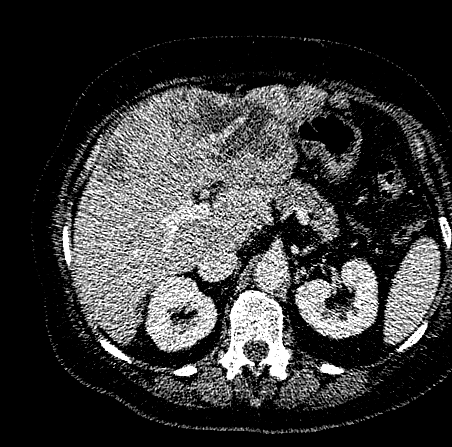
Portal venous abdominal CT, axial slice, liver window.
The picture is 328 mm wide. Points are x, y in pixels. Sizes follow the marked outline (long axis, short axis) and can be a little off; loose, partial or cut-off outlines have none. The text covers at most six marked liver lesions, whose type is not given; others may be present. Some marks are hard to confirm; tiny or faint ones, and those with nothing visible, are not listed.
There are three marked areas on this slice; they are parts of two liver lesions. (1a) Large poorly enhancing, hypoattenuating part, mainly in the left lobe, at (233, 129). (1b) Hypoattenuating part in the right lobe, anteriorly, at (114, 166). (2) Hypoattenuating lesion, 10 x 8 mm, in the left hepatic lobe, subcapsular, at (292, 94). Part 1a is hypoattenuating to the liver parenchyma by about 40 HU (45 versus 85 HU).